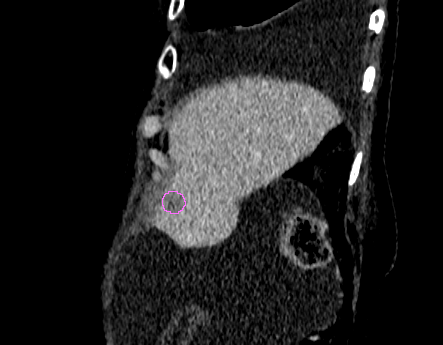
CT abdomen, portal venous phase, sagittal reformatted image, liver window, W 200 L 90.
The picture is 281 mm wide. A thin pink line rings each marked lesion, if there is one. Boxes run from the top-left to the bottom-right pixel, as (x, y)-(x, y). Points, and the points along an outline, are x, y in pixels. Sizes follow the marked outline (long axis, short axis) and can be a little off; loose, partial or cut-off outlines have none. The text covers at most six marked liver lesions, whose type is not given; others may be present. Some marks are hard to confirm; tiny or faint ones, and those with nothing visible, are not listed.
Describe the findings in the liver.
Rounded hypoattenuating lesion in the right lobe, about 14 by 13 mm.
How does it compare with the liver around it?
It measures about 75 HU against about 100 HU in the liver around it.